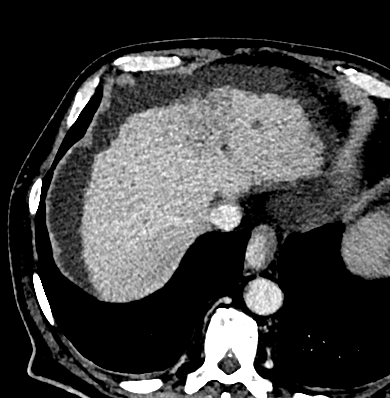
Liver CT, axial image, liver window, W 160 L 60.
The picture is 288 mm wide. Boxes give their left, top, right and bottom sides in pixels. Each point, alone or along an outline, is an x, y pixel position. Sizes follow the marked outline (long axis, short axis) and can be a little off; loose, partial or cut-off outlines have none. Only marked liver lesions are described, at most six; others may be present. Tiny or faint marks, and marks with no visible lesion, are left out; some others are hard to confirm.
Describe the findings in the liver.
This slice shows a hypoattenuating lesion in the left lobe, about 8 mm.
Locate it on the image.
Its outline runs through (255, 120) (259, 120) (261, 122) (261, 127) (253, 127) (252, 124).